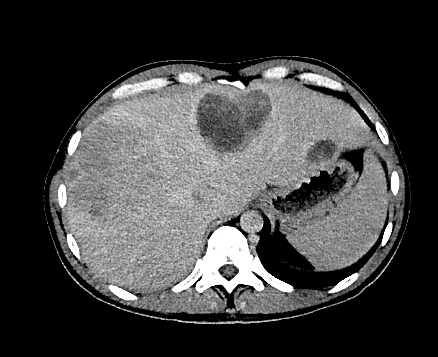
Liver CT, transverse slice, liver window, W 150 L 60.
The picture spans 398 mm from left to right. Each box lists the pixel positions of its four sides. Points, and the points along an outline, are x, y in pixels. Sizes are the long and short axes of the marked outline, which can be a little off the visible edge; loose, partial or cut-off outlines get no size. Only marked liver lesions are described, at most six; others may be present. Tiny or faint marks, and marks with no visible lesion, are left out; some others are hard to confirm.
- Findings: At least three marked liver lesions are seen on this slice. (1) Round hypoattenuating mass lesion, 70 by 59 mm, in the left lobe, outline (250, 90) (260, 90) (265, 93) (269, 99) (270, 110) (260, 131) (243, 148) (239, 150) (232, 152) (219, 152) (215, 150) (206, 142) (200, 133) (200, 130) (197, 124) (197, 109) (200, 100) (208, 93) (224, 94) (229, 97) (232, 97) (236, 92). (2) Hypoattenuating focal lesion, 29 by 19 mm, in the left liver lobe, outline (321, 140) (332, 141) (336, 147) (335, 152) (330, 158) (319, 162) (312, 162) (308, 160) (307, 153) (309, 149) (316, 142). (3) Hypoattenuating focal lesion, 10 by 8 mm, in the liver, outline (195, 191) (198, 191) (200, 193) (202, 198) (201, 200) (194, 199) (192, 195).
- Appearance: Lesion 1 is hypoattenuating to the liver parenchyma by about 40 HU (40 versus 80 HU).
- Impression: Multiple liver lesions, up to 7.0 cm here. All are hypoattenuating to the liver.